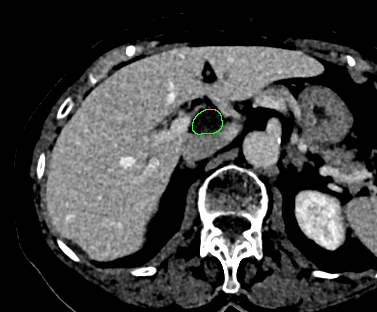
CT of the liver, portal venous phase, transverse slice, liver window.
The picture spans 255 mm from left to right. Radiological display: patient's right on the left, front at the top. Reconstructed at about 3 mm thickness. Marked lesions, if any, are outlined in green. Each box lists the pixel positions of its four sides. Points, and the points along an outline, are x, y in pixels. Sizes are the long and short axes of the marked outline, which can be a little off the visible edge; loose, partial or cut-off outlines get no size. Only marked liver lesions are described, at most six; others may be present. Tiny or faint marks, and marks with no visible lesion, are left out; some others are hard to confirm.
Hypoattenuating focal lesion in the liver, about 21 x 16 mm. Its attenuation is about 15 HU; the adjacent liver is about 100 HU. Its margin is well defined.